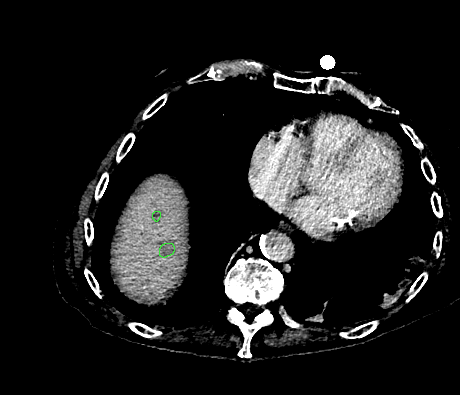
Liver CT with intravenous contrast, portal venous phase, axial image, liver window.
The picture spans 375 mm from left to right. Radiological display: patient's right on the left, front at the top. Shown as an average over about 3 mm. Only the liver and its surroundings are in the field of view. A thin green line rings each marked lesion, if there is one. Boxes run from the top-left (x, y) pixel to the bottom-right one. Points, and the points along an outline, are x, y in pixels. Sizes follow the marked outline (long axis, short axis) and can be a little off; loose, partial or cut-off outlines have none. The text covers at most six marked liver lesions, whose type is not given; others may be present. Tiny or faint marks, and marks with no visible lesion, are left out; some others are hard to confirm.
Findings: Two marked liver lesions are seen on this slice. (1) 13 x 10 mm ovoid faintly hypoattenuating focal lesion in the right hepatic lobe, at (167, 249). (2) Hypoattenuating lesion, 7 mm, in the right lobe, at (156, 215). At this size, lesion 2 is too small to characterize. Lesion 1 is hypoattenuating to the liver parenchyma by about 15 HU (85 versus 100 HU).
IMPRESSION: Multiple liver lesions in the right lobe, up to 1.3 cm here.